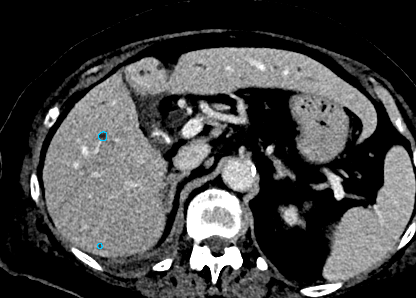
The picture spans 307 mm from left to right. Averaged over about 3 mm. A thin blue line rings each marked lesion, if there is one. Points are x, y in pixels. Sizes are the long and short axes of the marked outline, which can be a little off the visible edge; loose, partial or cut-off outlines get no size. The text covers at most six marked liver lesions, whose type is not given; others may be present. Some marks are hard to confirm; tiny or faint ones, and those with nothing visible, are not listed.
Liver CT, portal venous phase, axial image, liver window.
- Findings: Two marked liver lesions are seen on this slice. (1) 0.6 cm hypoattenuating focal lesion in the right lobe, at (102, 136). (2) 0.3 cm hypoattenuating lesion in the right liver lobe, posteriorly, at (99, 245). At this size, lesion 2 is too small to characterize.
- Impression: Multiple liver lesions in the right lobe, up to 6 mm here.